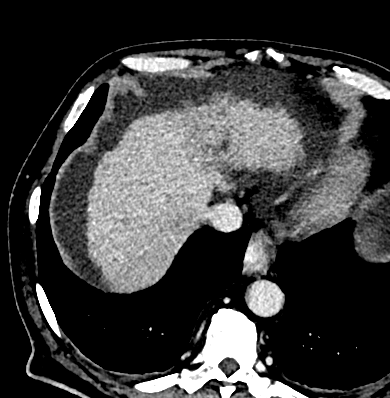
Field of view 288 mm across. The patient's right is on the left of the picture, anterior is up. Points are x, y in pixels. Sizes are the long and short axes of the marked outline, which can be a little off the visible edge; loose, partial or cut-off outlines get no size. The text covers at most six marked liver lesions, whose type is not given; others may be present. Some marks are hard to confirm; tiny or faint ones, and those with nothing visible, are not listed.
CT of the upper abdomen, axial slice, narrow liver window (level 60, width 160 HU).
This slice shows a lobulated heterogeneous lesion in the left liver lobe. This slice passes near its upper end. It is heterogeneous, ranging from about 30 to 90 HU. It may consist of adjoining lesions. Location on the image: (200, 140).